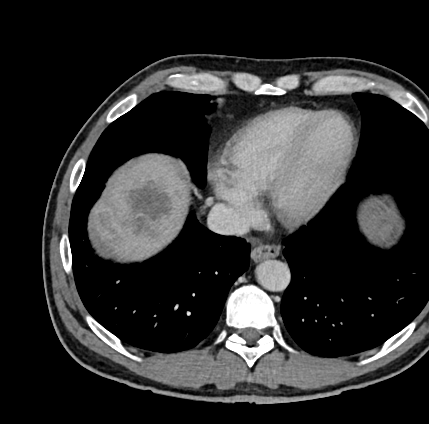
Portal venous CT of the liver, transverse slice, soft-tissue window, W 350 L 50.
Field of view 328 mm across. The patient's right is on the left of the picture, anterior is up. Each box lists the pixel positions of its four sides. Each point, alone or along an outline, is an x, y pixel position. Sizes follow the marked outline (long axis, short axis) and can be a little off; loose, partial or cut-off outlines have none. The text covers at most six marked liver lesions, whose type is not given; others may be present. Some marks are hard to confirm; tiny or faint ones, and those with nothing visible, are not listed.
- Findings: A hypoattenuating, poorly enhancing lesion is seen mainly in the right lobe. It is larger on the slices below.
- Appearance: It is hypoattenuating to the liver parenchyma by about 45 HU (40 versus 85 HU).
- Position: It lies at (151, 203).
- Impression: Hypoattenuating, poorly enhancing lesion mainly in the right lobe on this slice.